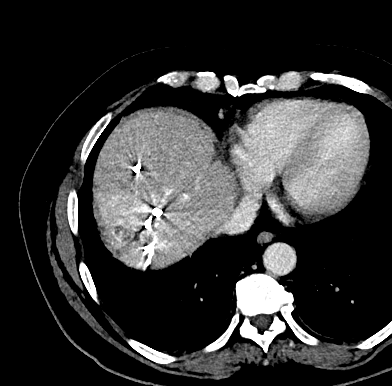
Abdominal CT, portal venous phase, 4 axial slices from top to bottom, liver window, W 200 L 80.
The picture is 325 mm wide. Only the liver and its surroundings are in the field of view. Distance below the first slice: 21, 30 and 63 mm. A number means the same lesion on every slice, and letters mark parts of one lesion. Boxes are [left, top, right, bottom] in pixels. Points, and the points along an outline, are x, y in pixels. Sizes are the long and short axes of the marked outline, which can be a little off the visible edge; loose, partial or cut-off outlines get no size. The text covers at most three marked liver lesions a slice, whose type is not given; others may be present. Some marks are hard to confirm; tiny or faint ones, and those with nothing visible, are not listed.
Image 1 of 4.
(1) A hypoattenuating lesion is seen in the right lobe. This slice passes near its upper end. It is hypoattenuating to the liver parenchyma by about 25 HU (80 versus 105 HU). It lies at (131, 238).
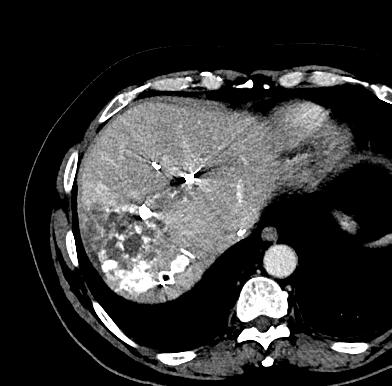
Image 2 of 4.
Two focal liver lesions are marked on this slice. (1) Large heterogeneous mass lesion, in the right liver lobe, at (140, 265). (2) Hypoattenuating lesion, in the liver, at (176, 187). A markedly hyperattenuating focus of over 1000 HU lies within lesion 1 at (162, 282).
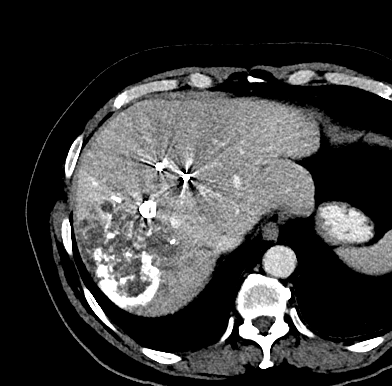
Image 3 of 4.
(1) There is a large heterogeneous mass lesion in the right liver lobe. A markedly hyperattenuating focus of over 300 HU lies within it at (107, 286). It lies at (138, 269).
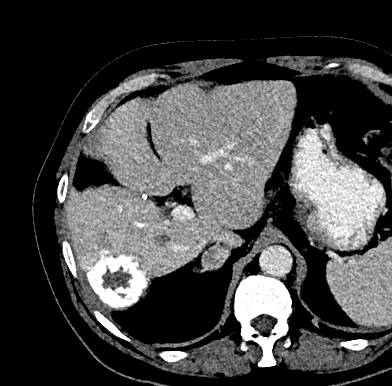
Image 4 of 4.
There are at least three marked areas on this slice; they are parts of at least two liver lesions. (1a) Heterogeneous part, in the right lobe, posteriorly, subcapsular, at (118, 279). This slice passes near its lower end. (3) Ovoid hypoattenuating lesion, in the left liver lobe, at (207, 88). This slice passes near its upper end. (1b) Hypoattenuating part in the right hepatic lobe, at (162, 239). This slice passes near its lower end. Part 1a contains markedly hyperattenuating material (over 300 HU) at (110, 297).
Impression: These slices show three marked liver lesions in both lobes.